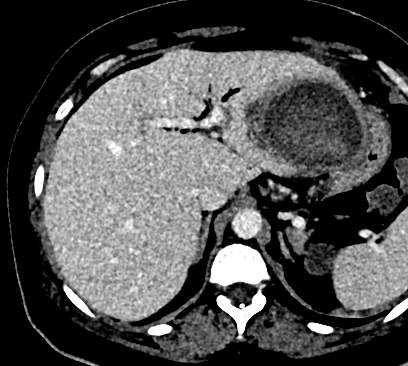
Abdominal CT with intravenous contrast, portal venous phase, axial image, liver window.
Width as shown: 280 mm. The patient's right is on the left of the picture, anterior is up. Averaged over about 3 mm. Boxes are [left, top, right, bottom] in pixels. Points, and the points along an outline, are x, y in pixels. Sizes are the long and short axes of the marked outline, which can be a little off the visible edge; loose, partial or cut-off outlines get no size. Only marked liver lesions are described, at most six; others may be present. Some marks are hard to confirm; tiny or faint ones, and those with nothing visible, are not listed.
Findings: There is an ovoid poorly enhancing, hypoattenuating lesion mostly in the left hepatic lobe, measuring about 8.4 x 6.2 cm. Its attenuation is about 50 HU; the adjacent liver is about 110 HU. Its edge follows 317,77 332,81 342,89 344,98 353,107 361,124 361,145 357,152 350,159 341,164 296,164 283,160 271,153 263,145 258,144 252,138 245,119 246,107 249,104 260,100 279,84 293,78.
IMPRESSION: Ovoid poorly enhancing, hypoattenuating lesion, 8.4 cm, mostly in the left hepatic lobe.